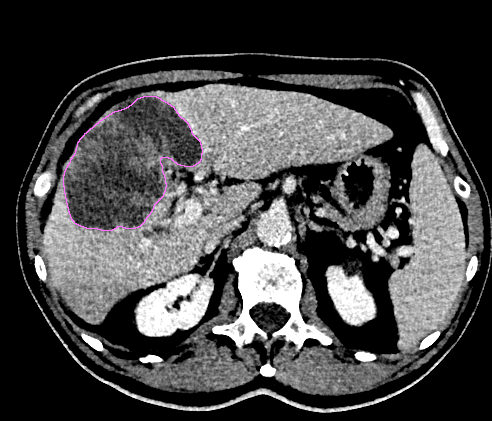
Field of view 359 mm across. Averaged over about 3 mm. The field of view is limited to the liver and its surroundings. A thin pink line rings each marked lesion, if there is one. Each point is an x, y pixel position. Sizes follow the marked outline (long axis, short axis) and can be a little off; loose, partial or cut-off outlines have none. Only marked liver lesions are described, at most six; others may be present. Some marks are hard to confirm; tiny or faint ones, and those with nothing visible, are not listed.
Liver CT, portal venous phase, transverse slice, liver window, W 150 L 70.
On this image: A hypoattenuating lesion is seen mainly in the right lobe; it measures about 110 by 72 mm on this slice. Its attenuation is about 35 HU; the adjacent liver is about 90 HU. It is well defined.
Impression: Hypoattenuating lesion mainly in the right lobe, up to 11.0 cm here.